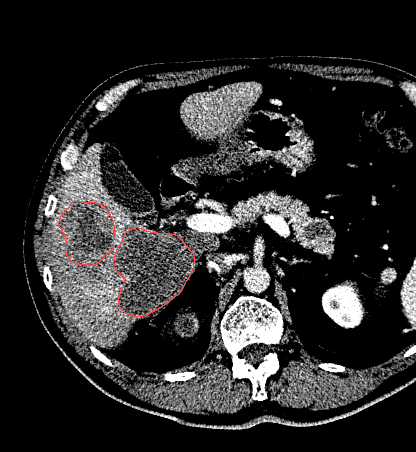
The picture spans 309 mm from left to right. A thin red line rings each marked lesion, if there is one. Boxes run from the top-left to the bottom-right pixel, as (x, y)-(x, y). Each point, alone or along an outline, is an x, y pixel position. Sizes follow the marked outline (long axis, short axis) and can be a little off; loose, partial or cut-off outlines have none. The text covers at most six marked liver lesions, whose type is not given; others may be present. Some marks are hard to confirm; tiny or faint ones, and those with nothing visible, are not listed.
Portal venous abdominal CT, axial slice, liver window.
One marked liver lesion appears as two separate parts on this slice. (1a) Poorly enhancing, hypoattenuating part, 68 by 56 mm, mainly in the right lobe, subcapsular, at (155, 267). (1b) 48 by 37 mm ovoid hypoattenuating part in the right hepatic lobe, at (88, 227). Part 1a's attenuation is about 45 HU; the adjacent liver is about 80 HU.